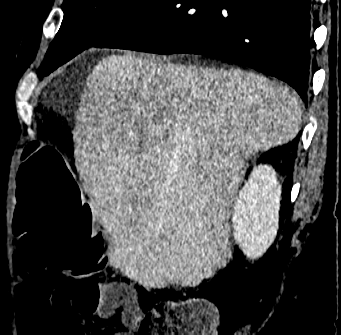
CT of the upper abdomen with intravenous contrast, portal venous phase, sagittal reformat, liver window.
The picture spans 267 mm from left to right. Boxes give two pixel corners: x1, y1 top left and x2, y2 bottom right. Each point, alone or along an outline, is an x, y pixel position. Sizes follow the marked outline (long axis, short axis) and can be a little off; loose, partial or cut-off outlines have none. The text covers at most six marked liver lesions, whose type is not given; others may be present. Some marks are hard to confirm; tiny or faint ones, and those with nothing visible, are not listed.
{"findings": "This plane shows a large lobulated lesion with heterogeneous contrast enhancement mainly in the right lobe.", "appearance": "It could be a cluster of lesions or two adjacent lesions that have merged.", "position": "It lies at (120, 109).", "impression": "Large lobulated lesion with heterogeneous contrast enhancement mainly in the right lobe."}